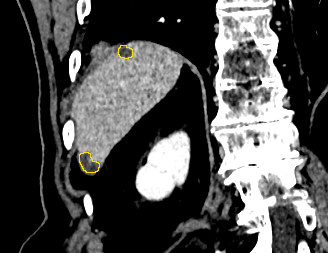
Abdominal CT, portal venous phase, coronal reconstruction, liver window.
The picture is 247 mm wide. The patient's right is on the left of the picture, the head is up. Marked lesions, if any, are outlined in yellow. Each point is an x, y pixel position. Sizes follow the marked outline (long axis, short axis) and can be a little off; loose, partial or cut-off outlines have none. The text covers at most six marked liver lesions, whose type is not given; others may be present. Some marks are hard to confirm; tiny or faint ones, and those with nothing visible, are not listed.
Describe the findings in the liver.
This plane shows two marked liver lesions. (1) 17 x 10 mm hypoattenuating, poorly enhancing lesion in the right hepatic lobe, subcapsular, at (88, 165). (2) 10 x 8 mm hypoattenuating lesion in the right lobe, at (125, 52).
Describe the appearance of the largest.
Lesion 1 measures about 35 HU against about 105 HU in the liver around it.